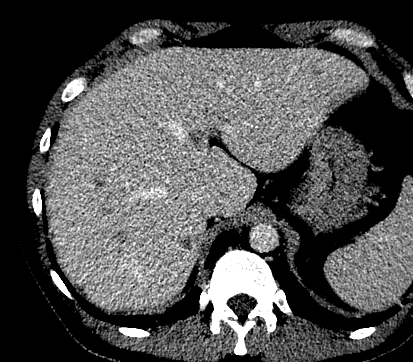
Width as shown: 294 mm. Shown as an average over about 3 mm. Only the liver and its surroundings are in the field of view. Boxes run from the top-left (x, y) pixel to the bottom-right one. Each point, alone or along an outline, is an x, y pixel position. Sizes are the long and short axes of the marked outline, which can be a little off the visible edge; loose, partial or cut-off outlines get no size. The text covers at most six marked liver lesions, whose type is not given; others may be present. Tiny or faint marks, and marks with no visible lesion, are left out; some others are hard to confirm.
Liver CT, axial slice, liver window, W 150 L 90.
{"findings": "This slice shows at least three marked liver lesions. (1) Hypoattenuating focal lesion, 0.9 cm, in the liver, within (181, 237) to (191, 248). (2) Hypoattenuating focal lesion, in the liver, at (195, 137). (3) Hypoattenuating lesion in the right hepatic lobe, at (99, 183). This slice passes near its upper end. At this size, lesion 1 is too small to characterize.", "impression": "Multiple liver lesions. All are hypoattenuating to the liver."}